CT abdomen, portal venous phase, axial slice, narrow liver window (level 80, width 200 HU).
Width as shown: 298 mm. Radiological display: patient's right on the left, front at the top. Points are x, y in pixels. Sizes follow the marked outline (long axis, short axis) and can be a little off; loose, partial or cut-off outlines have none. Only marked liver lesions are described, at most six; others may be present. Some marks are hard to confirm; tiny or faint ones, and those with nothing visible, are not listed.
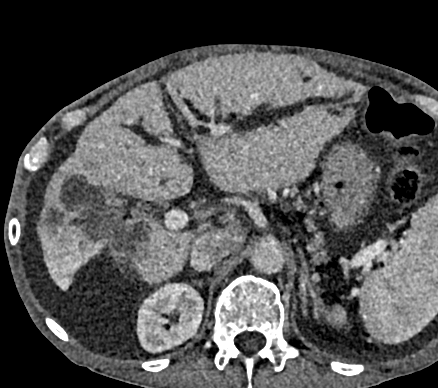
Large hypoattenuating mass lesion in the right hepatic lobe. It measures about 50 HU against about 95 HU in the liver around it. It is partially enhancing, ranging from about 30 to 85 HU. It could be a cluster of lesions or two adjacent lesions that have merged. Position: (92, 208).